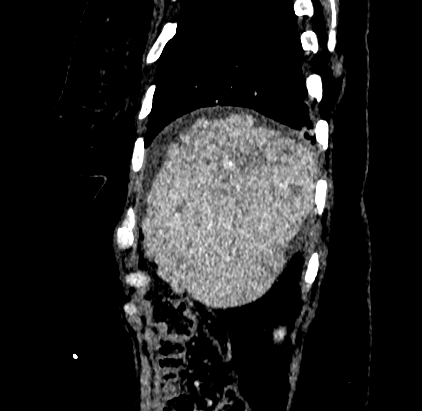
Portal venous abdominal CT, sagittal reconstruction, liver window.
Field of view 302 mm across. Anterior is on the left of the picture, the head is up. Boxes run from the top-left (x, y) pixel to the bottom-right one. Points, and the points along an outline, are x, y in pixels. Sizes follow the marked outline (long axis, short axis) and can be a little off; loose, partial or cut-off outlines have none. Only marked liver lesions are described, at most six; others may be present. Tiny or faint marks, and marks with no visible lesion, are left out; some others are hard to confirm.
At least four marked liver lesions are seen on this plane. (1) Hypoattenuating lesion in the right liver lobe, at (243, 160). (2) Hypoattenuating, poorly enhancing focal lesion, 1.0 x 0.9 cm, in the right lobe, toward the back, within (289, 185) to (301, 195). (3) Hypoattenuating focal lesion, in the right hepatic lobe, toward the back, at (270, 268). (4) 0.4 cm hypoattenuating lesion in the right liver lobe, posteriorly, within (283, 148) to (287, 151). Lesion 4 is too small to characterize. Lesion 1's attenuation is about 60 HU; the adjacent liver is about 85 HU. It could be a cluster of lesions or two adjacent lesions that have merged.